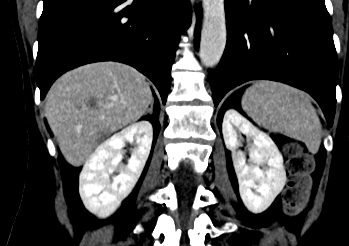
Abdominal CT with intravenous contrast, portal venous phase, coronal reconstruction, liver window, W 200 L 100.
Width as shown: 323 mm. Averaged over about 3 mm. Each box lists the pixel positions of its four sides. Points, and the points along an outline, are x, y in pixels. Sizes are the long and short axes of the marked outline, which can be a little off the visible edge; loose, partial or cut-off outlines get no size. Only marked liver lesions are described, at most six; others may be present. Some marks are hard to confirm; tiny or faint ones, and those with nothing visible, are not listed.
FINDINGS: Two marked liver lesions are seen on this plane. (1) Round hypoattenuating lesion, 12 by 11 mm, in the right liver lobe, within left=86, top=97, right=97, bottom=108. (2) Hypoattenuating lesion, in the right liver lobe, at (101, 134). Lesion 1 is hypoattenuating to the liver parenchyma by about 40 HU (70 versus 110 HU).
Summary: Two liver lesions in the right lobe, the largest 1.2 cm on this plane.